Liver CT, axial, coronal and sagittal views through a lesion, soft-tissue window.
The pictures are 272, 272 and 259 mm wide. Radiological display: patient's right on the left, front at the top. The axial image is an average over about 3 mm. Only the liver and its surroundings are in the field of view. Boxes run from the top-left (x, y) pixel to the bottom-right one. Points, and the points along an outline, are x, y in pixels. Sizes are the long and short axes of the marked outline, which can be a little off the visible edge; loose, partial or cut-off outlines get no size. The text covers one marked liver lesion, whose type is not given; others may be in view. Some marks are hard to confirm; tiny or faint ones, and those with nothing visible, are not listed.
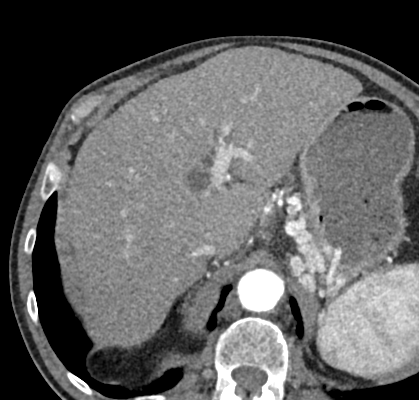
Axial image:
Hypoattenuating lesion in the liver, about 16 by 15 mm. Its attenuation is about 10 HU; the adjacent liver is about 65 HU. It is well defined. Position: (186, 168) to (209, 190).
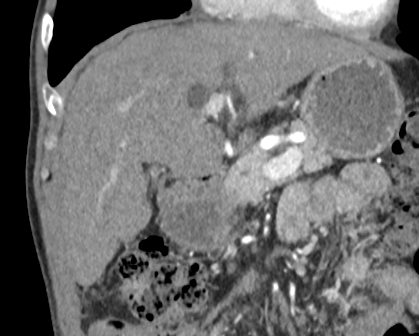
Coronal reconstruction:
18 by 15 mm. Location on the image: (186, 82) to (209, 107).
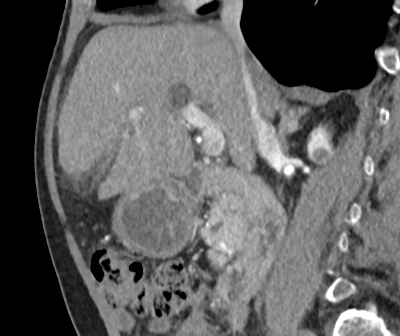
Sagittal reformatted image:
18 by 15 mm. Its bounding box is (168, 82) to (190, 107).
Summary: The lesion is 1.6 x 1.5 x 1.8 cm in extent (transverse x anteroposterior x craniocaudal), about 2.1 mL.